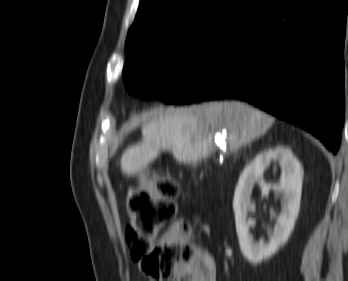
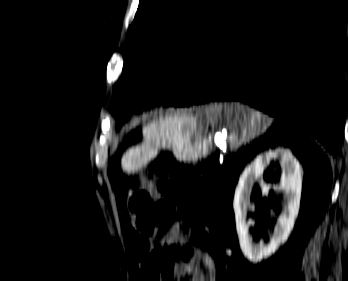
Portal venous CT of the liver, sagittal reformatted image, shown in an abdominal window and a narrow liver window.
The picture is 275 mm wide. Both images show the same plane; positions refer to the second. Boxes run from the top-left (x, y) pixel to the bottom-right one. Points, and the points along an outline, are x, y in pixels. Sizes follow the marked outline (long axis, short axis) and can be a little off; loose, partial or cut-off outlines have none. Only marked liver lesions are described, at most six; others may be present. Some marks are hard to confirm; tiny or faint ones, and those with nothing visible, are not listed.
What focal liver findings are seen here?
This plane shows a lesion in the liver, subcapsular.
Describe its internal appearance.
Its attenuation is heterogeneous. A markedly hyperattenuating focus of over 1000 HU lies within it at (219, 137).
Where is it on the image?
Position: (224, 119).